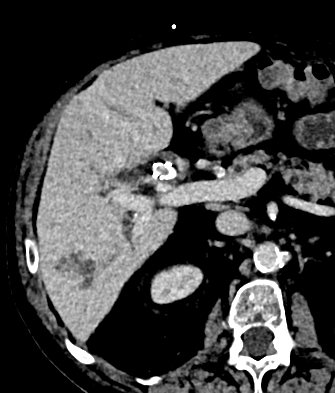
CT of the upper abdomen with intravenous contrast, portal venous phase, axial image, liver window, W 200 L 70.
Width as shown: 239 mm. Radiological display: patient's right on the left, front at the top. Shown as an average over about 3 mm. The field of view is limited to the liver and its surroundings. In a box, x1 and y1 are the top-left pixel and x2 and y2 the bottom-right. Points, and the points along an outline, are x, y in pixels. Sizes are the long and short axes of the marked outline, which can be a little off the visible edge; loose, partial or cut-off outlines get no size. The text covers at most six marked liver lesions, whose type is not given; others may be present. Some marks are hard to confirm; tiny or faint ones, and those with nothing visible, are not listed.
Findings: Hypoattenuating lesion in the right hepatic lobe, posteriorly, about 30 by 20 mm. It measures about 60 HU against about 105 HU in the liver around it. It is partially enhancing, ranging from about 35 to 90 HU. Its outline runs through 70,252 81,252 85,258 94,262 95,271 93,278 91,284 86,288 81,287 77,279 66,273 62,273 55,268 58,260.
Summary: Hypoattenuating lesion in the right hepatic lobe, 3.0 cm on this slice.